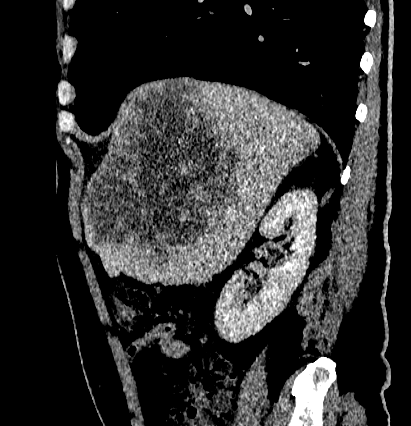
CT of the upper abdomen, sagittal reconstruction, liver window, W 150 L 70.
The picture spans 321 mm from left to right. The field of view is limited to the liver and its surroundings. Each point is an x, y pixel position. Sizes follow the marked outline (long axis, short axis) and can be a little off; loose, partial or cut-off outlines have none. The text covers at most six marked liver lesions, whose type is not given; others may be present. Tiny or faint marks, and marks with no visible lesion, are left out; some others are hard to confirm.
This plane shows a large hypoattenuating lesion mostly in the right hepatic lobe. It is hypoattenuating to the liver parenchyma by about 40 HU (40 versus 80 HU). Position: (172, 165).